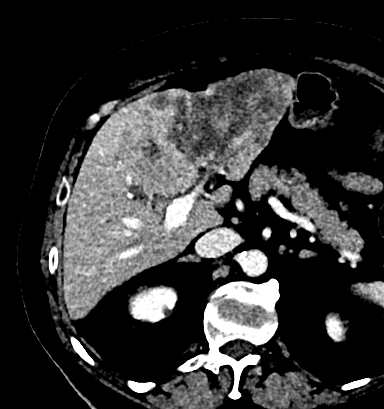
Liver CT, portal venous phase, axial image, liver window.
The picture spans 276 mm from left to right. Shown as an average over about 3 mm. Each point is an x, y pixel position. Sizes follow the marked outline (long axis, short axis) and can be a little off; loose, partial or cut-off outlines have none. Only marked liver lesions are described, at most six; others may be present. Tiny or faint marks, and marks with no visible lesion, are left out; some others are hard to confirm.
On this image: One marked liver lesion appears as two separate parts on this slice. (1a) Lobulated poorly enhancing, hypoattenuating part, 98 by 53 mm overall, mostly in the left hepatic lobe, subcapsular, at (235, 113). (1b) Mildly hypoattenuating part in the liver, at (154, 152). Part 1a is hypoattenuating to the liver parenchyma by about 40 HU (55 versus 95 HU). It may consist of adjoining lesions.